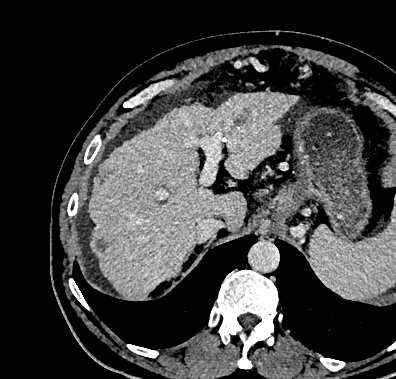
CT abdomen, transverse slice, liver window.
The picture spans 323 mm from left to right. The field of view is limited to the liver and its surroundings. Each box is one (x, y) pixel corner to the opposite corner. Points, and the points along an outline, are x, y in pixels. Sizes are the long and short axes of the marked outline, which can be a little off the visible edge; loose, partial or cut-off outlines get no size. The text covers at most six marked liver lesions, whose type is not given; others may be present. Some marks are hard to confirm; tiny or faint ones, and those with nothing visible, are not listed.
Findings: This slice shows at least two marked liver lesions. (1) Oval hypoattenuating lesion in the liver, at (241, 118). It is larger on the slices above. (2) Hypoattenuating lesion, 12 by 11 mm, in the liver, within (96, 238) to (108, 251). Lesion 1's attenuation is about 55 HU; the adjacent liver is about 90 HU.
Conclusion: Multiple liver lesions.